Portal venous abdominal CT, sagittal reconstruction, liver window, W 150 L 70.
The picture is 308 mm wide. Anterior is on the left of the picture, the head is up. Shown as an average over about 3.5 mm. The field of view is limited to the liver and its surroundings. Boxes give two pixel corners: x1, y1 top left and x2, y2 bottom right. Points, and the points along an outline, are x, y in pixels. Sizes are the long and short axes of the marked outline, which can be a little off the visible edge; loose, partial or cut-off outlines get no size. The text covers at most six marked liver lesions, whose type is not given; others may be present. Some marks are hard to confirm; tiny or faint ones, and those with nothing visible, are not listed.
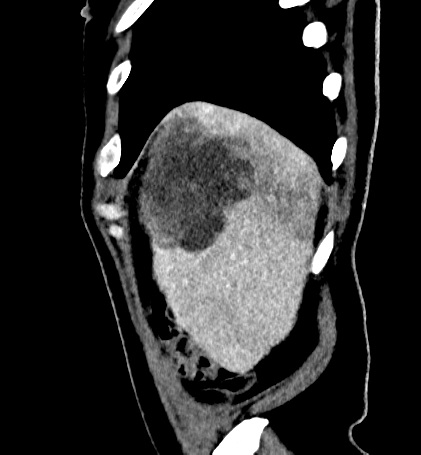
FINDINGS: A poorly enhancing, hypoattenuating lesion is seen in the right liver lobe; it measures about 99 x 84 mm on this plane. It is hypoattenuating to the liver parenchyma by about 55 HU (40 versus 95 HU). Position: x1=141 y1=119 x2=254 y2=251.
Summary: Poorly enhancing, hypoattenuating lesion, 9.9 cm, in the right liver lobe.